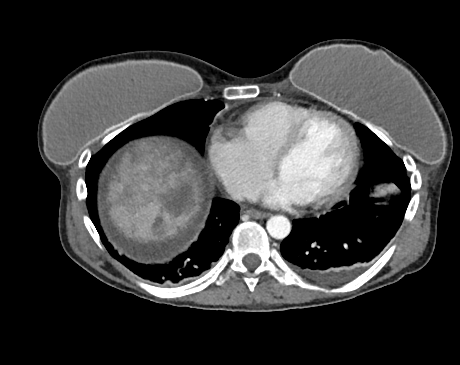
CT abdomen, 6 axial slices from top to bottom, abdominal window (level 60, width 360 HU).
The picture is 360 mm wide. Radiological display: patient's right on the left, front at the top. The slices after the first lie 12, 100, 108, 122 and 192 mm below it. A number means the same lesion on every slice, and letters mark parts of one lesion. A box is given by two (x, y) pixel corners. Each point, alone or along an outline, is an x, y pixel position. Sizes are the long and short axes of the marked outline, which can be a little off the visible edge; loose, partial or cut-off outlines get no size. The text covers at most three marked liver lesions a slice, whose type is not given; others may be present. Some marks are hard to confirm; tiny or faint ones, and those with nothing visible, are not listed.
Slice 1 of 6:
This slice shows at least two marked areas that join into one lesion outside it. (1a) Hypoattenuating part in the right hepatic lobe, at (178, 199). It is larger on the slices below. (1b) Part, in the liver, subcapsular, at (173, 151). This slice passes near its upper end. Part 1a's attenuation is about 35 HU; the adjacent liver is about 85 HU. Its attenuation is heterogeneous, from about 15 to 75 HU.
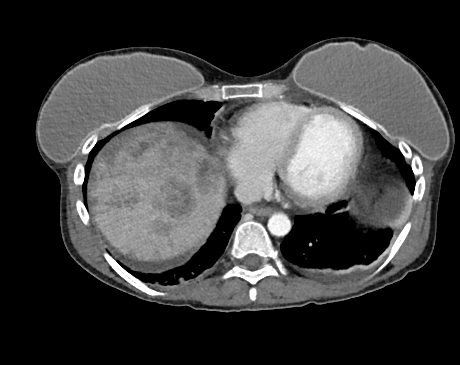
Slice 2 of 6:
There are four marked areas on this slice; they are parts of three liver lesions. (1a) Large hypoattenuating part, mainly in the right lobe, at (176, 199). (1b) Hypoattenuating part, in the right lobe, at (136, 150). (2) Hypoattenuating lesion, in the right liver lobe, at (127, 199). Part 1a's attenuation is about 60 HU; the adjacent liver is about 90 HU. It could be a cluster of lesions or two adjacent lesions that have merged.
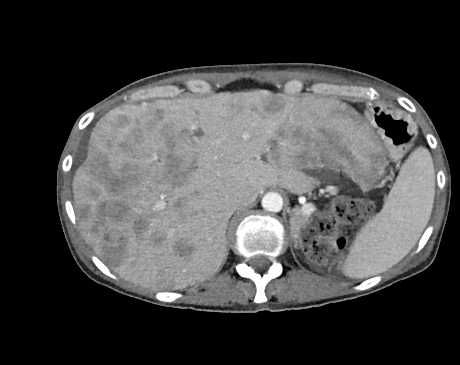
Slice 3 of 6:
There are at least six marked areas on this slice; they are parts of at least five liver lesions. (1a) Large hypoattenuating part, mostly in the right hepatic lobe, at (130, 160). (3) Large hypoattenuating lesion, mostly in the left hepatic lobe, at (317, 146). (4) Hypoattenuating focal lesion, 18 x 16 mm, in the right hepatic lobe, posteriorly, within (173, 238)-(195, 258). Part 1a's attenuation is about 85 HU; the adjacent liver is about 105 HU. It is heterogeneous, ranging from about 55 to 110 HU.
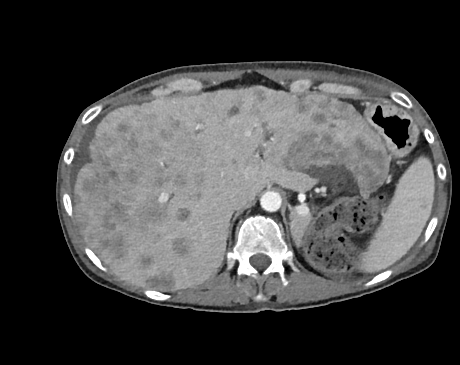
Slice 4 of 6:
This slice shows at least ten marked areas, which belong to at least nine liver lesions. (1a) Large lobulated hypoattenuating part mainly in the right lobe, at (126, 155). (3) Large hypoattenuating lesion mostly in the left hepatic lobe, at (315, 147). (5) 23 x 15 mm oval hypoattenuating lesion in the right liver lobe, posteriorly, within (146, 272)-(174, 290). Part 1a measures about 85 HU against about 105 HU in the liver around it. Its outline is notched, as when neighboring lesions touch.
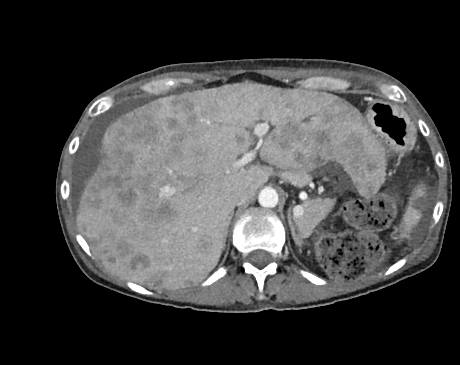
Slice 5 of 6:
Five focal liver lesions are marked on this slice. (1) Large mildly hypoattenuating lesion mostly in the right hepatic lobe, at (141, 155). (3) Large hypoattenuating lesion, mainly in the left lobe, at (313, 147). (5) Hypoattenuating focal lesion in the right hepatic lobe, posteriorly, at (156, 281). Lesion 1 measures about 85 HU against about 100 HU in the liver around it. It could be a cluster of lesions or two adjacent lesions that have merged.
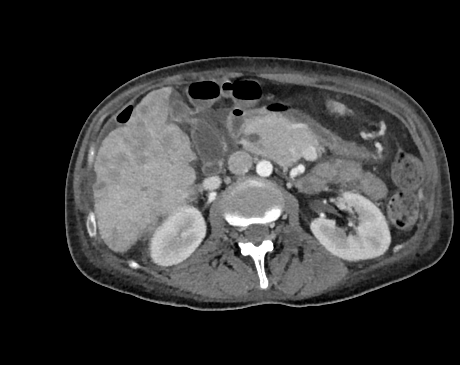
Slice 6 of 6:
(1) Large slightly hypoattenuating lesion in the right lobe. It is larger on the slices above. It measures about 90 HU against about 100 HU in the liver around it. Its outline is notched, as when neighboring lesions touch. Location on the image: (142, 138).
Summary: The scan holds more than 15 marked liver lesions in both lobes.